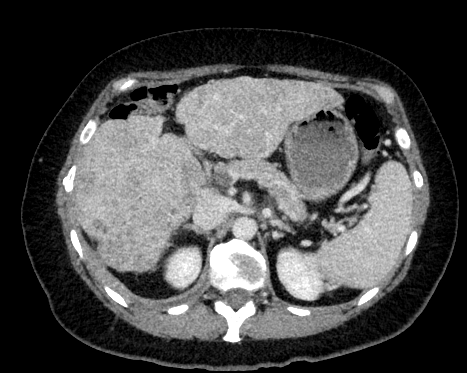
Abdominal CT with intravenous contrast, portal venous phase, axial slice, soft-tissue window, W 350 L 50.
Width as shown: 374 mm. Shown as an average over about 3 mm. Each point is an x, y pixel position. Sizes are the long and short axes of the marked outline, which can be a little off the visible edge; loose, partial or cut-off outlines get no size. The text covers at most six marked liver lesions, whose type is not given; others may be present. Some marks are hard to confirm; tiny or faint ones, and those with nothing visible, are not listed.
Description: Heterogeneously enhancing lesion in the right lobe. This slice passes near its lower end. It ranges from about 70 to 135 HU. It could be a cluster of lesions or two adjacent lesions that have merged. It lies at (106, 216).
Summary: Heterogeneously enhancing lesion in the right lobe.